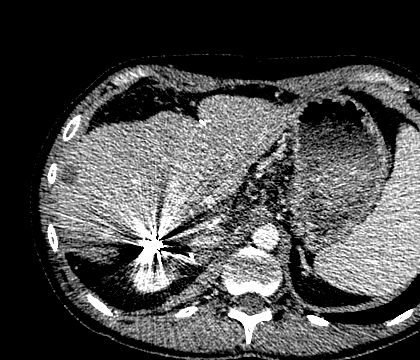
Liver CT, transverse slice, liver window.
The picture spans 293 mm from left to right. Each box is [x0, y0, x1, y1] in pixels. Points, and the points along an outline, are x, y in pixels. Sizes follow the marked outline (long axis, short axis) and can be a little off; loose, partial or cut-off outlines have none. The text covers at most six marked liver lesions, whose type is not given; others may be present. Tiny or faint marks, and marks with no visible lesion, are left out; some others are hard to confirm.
This slice shows two marked liver lesions. (1) 1.4 x 1.2 cm round hypoattenuating lesion in the right hepatic lobe, outline 66,165 73,165 76,167 77,174 74,182 71,184 64,183 60,179 60,172. (2) Hypoattenuating lesion, in the liver, at (212, 183). This slice passes near its lower end. Lesion 1's attenuation is about 45 HU; the adjacent liver is about 90 HU.